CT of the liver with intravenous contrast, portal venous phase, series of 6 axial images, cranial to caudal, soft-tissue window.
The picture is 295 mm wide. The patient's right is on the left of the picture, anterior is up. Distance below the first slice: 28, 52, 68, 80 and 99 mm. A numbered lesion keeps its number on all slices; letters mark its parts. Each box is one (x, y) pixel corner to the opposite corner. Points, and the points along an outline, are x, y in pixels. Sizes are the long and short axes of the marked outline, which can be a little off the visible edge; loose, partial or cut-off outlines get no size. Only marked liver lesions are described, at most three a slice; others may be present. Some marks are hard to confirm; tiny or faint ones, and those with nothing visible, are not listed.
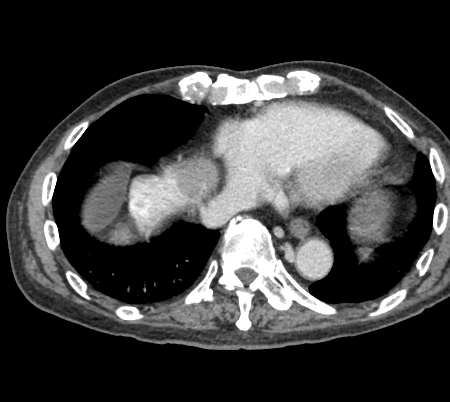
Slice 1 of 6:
(1) Large lesion mainly in the right lobe. Location on the image: (151, 201).
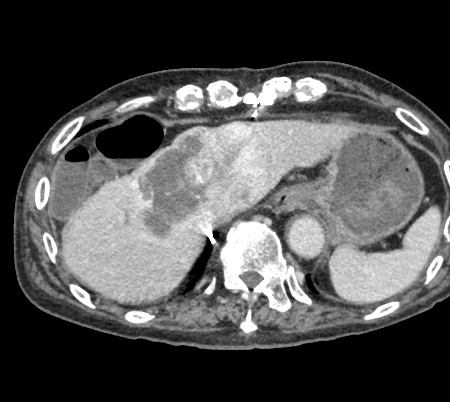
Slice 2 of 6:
(1) There is a lesion with heterogeneous contrast enhancement in the liver, subcapsular, measuring about 9.6 x 6.5 cm. It enhances only in part, measuring from about 35 to 195 HU. Position: (136, 121) to (267, 236).
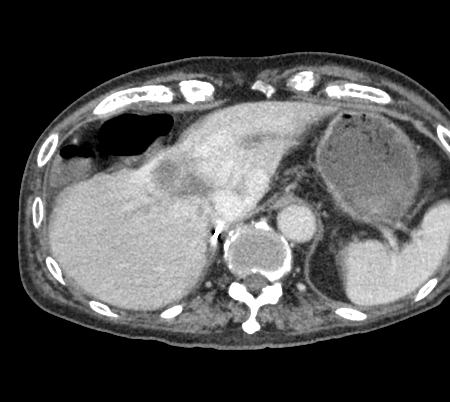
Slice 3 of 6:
(1) Heterogeneously enhancing mass in the liver, about 7.4 x 5.5 cm. Its values run from about 65 to 200 HU. Location on the image: (154, 132) to (265, 218).
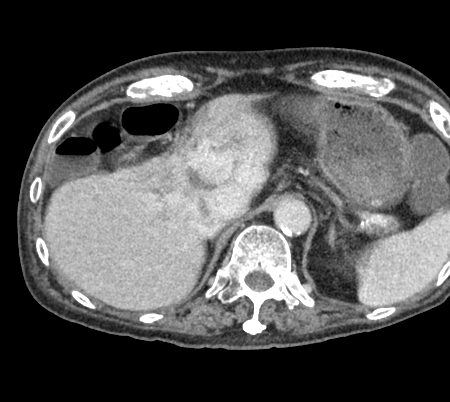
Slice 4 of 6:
(1) Heterogeneously enhancing mass lesion in the liver. It ranges from about 75 to 190 HU. Location on the image: (218, 182).
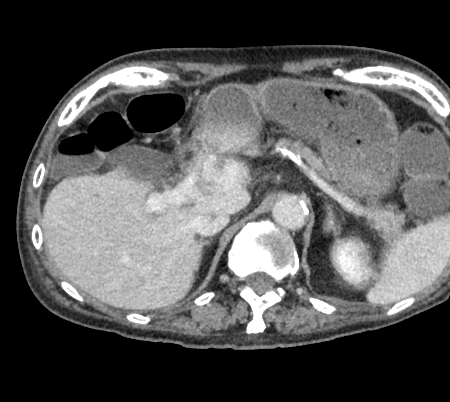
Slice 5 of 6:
(1) Hyperattenuating lesion in the liver. This slice passes near its lower end. It is hyperattenuating to the liver parenchyma by about 25 HU (155 versus 130 HU). It shows heterogeneous contrast enhancement, from about 105 to 185 HU. Position: (221, 183).
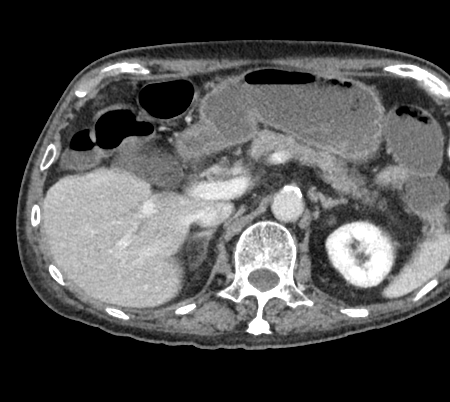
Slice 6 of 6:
No liver lesion is outlined on this slice. The liver measures about 130 HU.
IMPRESSION: These slices show one marked liver lesion.